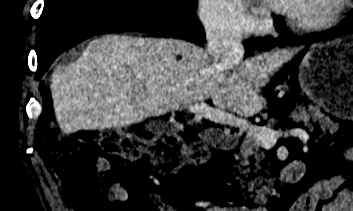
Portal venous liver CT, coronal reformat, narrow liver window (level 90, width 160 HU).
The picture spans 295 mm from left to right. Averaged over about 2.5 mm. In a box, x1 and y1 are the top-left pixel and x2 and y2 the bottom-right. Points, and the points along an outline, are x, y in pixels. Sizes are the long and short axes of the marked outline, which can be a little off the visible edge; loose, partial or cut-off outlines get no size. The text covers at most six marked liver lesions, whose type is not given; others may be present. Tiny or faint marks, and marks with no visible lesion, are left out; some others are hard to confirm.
FINDINGS: A hypoattenuating lesion is seen in the liver; it measures about 6 mm on this plane. It is too small to characterize. Its edge follows 178,54 181,55 181,59 179,60 176,59 176,55.
Conclusion: Hypoattenuating lesion in the liver, 6 mm on this plane.